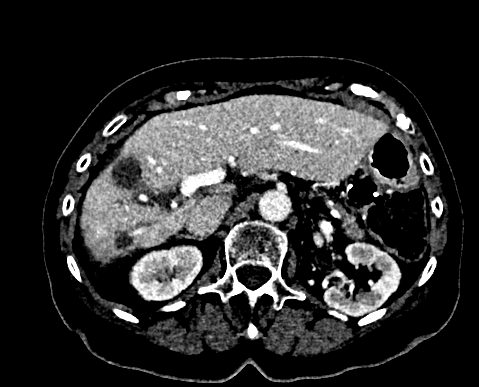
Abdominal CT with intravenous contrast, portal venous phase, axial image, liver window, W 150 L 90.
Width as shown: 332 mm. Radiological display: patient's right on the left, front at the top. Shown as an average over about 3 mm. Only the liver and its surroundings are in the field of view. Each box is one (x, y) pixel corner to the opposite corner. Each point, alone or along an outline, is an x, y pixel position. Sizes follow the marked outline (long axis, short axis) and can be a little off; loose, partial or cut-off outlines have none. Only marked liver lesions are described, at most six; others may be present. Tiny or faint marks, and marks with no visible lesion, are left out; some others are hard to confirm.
Findings: This slice shows two marked liver lesions. (1) 2.6 x 2.3 cm poorly enhancing, hypoattenuating lesion in the right liver lobe, outline 125,157 133,157 140,163 145,179 145,185 143,188 138,190 127,189 118,186 114,182 112,177 112,168 119,160. (2) Rounded hypoattenuating lesion, 1.4 x 1.3 cm, in the right liver lobe, posteriorly, outline 118,232 126,232 130,235 132,237 131,244 125,248 117,248 114,243 114,237. Lesion 1 is hypoattenuating to the liver parenchyma by about 65 HU (40 versus 105 HU).
Impression: Multiple liver lesions in the right lobe, up to 2.6 cm here.